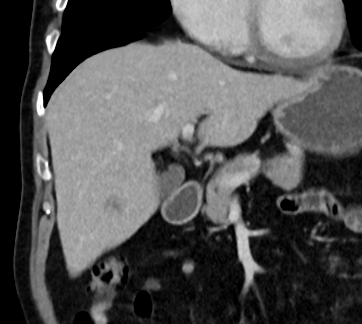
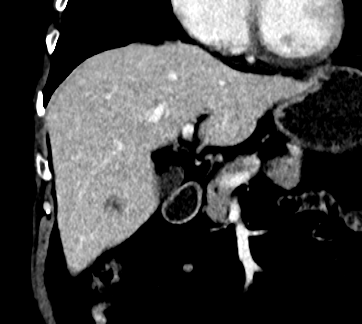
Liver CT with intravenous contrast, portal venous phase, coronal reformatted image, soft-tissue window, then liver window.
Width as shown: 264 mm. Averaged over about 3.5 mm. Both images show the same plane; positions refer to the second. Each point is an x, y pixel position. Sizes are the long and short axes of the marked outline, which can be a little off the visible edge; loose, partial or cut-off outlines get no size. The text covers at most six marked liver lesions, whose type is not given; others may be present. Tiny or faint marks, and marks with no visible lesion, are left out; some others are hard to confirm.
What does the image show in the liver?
Hypoattenuating lesion in the right hepatic lobe, about 16 by 16 mm.
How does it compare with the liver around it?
It measures about 75 HU against about 105 HU in the liver around it.